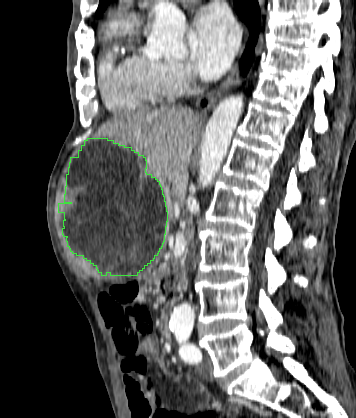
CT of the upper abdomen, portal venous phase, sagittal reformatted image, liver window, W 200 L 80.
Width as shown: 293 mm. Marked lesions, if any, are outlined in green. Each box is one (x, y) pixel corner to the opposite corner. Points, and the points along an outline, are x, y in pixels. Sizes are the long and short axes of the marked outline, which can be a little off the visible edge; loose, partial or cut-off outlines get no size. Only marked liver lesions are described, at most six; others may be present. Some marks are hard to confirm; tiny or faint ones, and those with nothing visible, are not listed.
On this image: This plane shows a hypoattenuating lesion in the left lobe, about 118 x 88 mm. Its attenuation is about 30 HU; the adjacent liver is about 85 HU. Its margin is well defined.
Summary: Hypoattenuating lesion, 11.8 cm, in the left lobe.